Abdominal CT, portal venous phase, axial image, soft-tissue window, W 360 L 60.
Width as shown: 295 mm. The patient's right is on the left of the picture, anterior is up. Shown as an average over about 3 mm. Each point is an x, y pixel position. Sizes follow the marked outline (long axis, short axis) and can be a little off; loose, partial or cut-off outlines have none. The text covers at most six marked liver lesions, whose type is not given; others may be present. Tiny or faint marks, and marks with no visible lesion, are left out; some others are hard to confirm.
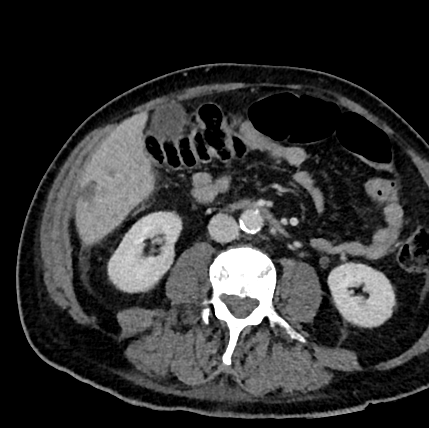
Description: This slice shows two marked liver lesions. (1) 1.6 x 1.2 cm hypoattenuating focal lesion in the right liver lobe, at (87, 193). (2) Hypoattenuating focal lesion, 0.5 cm, in the right liver lobe, at (111, 172). Lesion 2 is too small to characterize. Lesion 1 is hypoattenuating to the liver parenchyma by about 55 HU (35 versus 90 HU). Its margin is well defined.
Impression: Two liver lesions in the right lobe, the largest 1.6 cm on this slice.